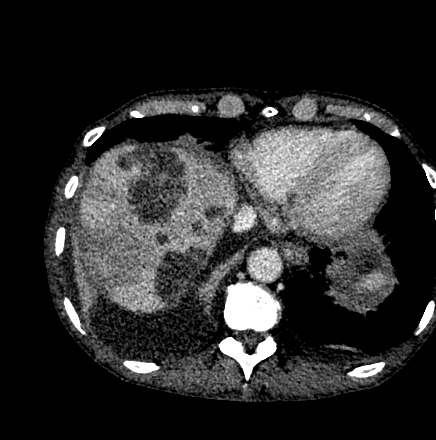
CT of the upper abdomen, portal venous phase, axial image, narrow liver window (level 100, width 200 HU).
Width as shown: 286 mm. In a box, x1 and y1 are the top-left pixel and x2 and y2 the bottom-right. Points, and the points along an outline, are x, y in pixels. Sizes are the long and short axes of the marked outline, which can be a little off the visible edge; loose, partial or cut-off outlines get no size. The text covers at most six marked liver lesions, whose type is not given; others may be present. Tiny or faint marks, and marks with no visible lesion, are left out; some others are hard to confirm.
Description: There are five marked areas on this slice; they are parts of three liver lesions. (1a) Poorly enhancing, hypoattenuating part, 55 x 49 mm, in the liver, outline 152,145 170,146 183,162 186,173 186,195 174,210 169,220 162,225 143,224 138,220 128,201 127,189 132,172 122,169 117,164 117,157 120,154 131,151 139,146. (1b) Lobulated poorly enhancing, hypoattenuating part mostly in the right hepatic lobe, at (188, 265). (2) 13 x 8 mm ovoid poorly enhancing, hypoattenuating lesion in the liver, outline 213,206 221,207 223,209 223,213 218,217 209,219 204,213 208,208. (1c) Hypoattenuating part, 9 mm, in the right liver lobe, outline 159,231 163,232 167,236 166,242 157,242 156,234. (3) Hypoattenuating lesion, 9 mm, in the liver, outline 194,222 200,222 202,224 203,231 201,233 193,231 192,224. Part 1a measures about 55 HU against about 110 HU in the liver around it. Its margin is well defined.
Summary: Multiple liver lesions. All are hypoattenuating to the liver.